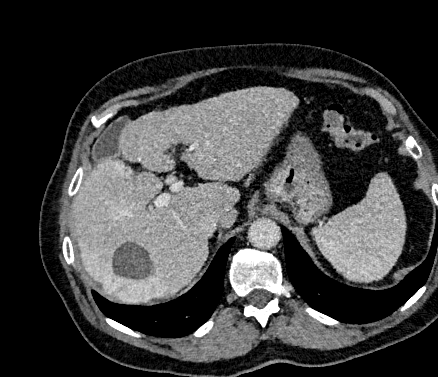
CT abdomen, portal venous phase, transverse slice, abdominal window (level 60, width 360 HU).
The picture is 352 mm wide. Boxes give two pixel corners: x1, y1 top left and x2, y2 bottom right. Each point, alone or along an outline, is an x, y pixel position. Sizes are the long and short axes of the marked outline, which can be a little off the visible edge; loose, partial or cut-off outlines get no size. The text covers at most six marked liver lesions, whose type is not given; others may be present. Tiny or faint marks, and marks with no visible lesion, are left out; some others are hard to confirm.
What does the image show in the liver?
A hypoattenuating mass is seen in the right lobe, toward the back; it measures about 34 by 29 mm on this slice.
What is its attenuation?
Its attenuation is about 30 HU; the adjacent liver is about 115 HU. Its margin is well defined.
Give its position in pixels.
Location on the image: x1=112 y1=243 x2=152 y2=278.